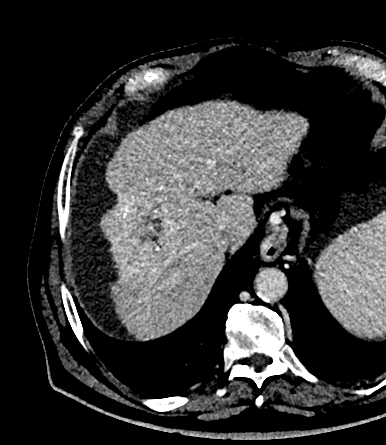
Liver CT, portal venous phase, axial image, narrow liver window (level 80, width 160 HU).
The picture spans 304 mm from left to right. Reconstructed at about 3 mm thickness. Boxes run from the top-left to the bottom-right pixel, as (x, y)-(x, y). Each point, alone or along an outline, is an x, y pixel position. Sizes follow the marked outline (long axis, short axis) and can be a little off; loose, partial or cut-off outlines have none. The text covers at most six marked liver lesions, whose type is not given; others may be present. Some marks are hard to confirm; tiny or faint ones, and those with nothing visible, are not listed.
- Findings: There is a rounded hypoattenuating focal lesion in the right lobe, measuring about 20 by 19 mm.
- Appearance: It is hypoattenuating to the liver parenchyma by about 25 HU (75 versus 100 HU).
- Position: Its edge follows (148, 217) (159, 221) (161, 229) (155, 241) (143, 240) (140, 237) (140, 223) (143, 219).
- Impression: Rounded hypoattenuating focal lesion in the right lobe, 2.0 cm on this slice.